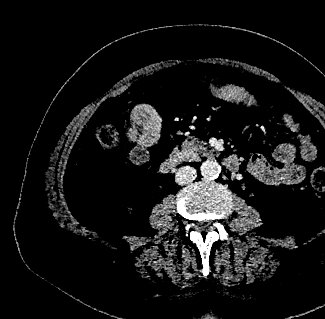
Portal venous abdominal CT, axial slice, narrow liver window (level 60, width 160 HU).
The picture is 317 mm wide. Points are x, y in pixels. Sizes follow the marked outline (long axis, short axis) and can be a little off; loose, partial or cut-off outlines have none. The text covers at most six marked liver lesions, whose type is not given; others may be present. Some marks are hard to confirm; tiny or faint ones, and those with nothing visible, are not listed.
Findings: There is a lesion in the liver, subcapsular. Position: (143, 117).
Conclusion: Lesion in the liver.